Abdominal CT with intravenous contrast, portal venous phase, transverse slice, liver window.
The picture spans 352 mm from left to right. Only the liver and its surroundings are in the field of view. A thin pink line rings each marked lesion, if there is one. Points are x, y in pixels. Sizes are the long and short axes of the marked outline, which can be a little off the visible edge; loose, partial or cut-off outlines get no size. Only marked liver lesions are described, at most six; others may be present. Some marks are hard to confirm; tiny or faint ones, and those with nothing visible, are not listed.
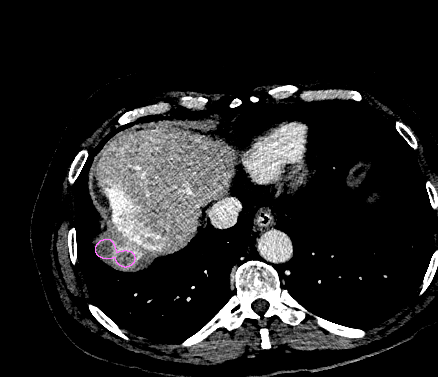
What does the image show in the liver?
Lobulated hypoattenuating mass lesion in the right liver lobe, posteriorly, abutting the liver capsule, about 32 by 15 mm overall.
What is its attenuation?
It measures about 70 HU against about 95 HU in the liver around it. Its outline is notched, as when neighboring lesions touch.